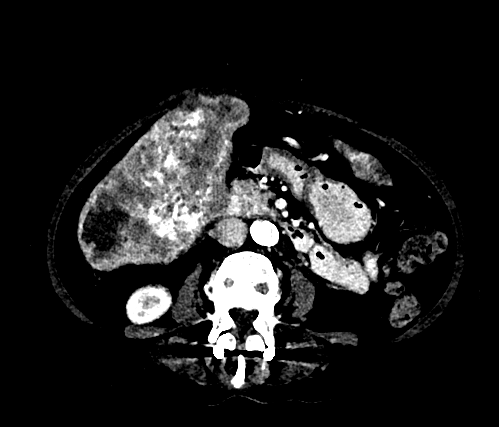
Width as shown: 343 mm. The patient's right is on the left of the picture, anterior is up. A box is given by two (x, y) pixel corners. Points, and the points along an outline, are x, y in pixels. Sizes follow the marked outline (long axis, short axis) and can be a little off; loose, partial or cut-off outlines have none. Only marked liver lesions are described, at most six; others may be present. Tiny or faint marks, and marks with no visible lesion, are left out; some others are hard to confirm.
Liver CT, transverse slice, narrow liver window (level 110, width 150 HU).
This slice shows two marked areas that join into one lesion outside it. (1a) Large heterogeneous part, in the liver, at (169, 187). (1b) Hypoattenuating part, in the left lobe, at (369, 169). Part 1a is heterogeneous, ranging from about 40 to 185 HU. Its outline is notched, as when neighboring lesions touch.